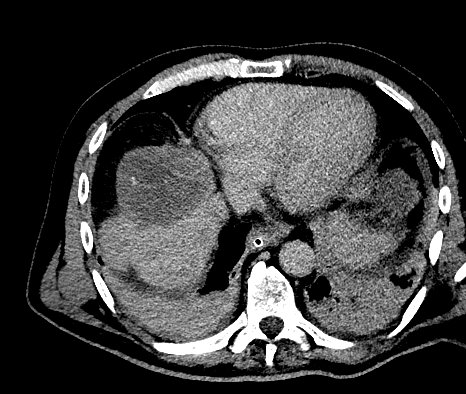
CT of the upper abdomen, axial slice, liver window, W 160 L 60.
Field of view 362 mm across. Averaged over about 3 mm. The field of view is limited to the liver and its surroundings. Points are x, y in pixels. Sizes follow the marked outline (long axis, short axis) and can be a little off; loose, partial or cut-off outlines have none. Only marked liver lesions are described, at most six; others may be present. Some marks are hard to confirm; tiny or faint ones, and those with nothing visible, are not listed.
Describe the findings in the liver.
Hypoattenuating mass mainly in the right lobe, about 76 by 64 mm.
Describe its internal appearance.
It measures about 40 HU against about 70 HU in the liver around it.